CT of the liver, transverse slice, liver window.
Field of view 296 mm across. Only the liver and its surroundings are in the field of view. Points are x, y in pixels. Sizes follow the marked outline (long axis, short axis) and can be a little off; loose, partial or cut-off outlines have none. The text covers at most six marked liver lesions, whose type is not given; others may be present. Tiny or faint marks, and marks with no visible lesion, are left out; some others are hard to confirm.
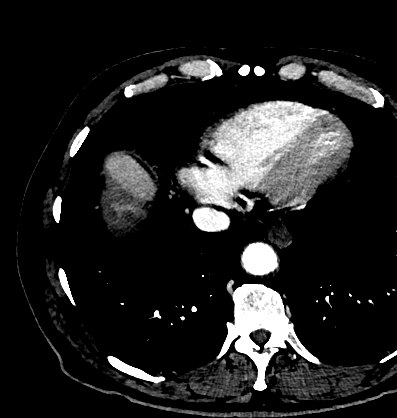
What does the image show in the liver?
Lesion in the right hepatic lobe. It is larger on the slices below.
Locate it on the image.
It lies at (128, 225).